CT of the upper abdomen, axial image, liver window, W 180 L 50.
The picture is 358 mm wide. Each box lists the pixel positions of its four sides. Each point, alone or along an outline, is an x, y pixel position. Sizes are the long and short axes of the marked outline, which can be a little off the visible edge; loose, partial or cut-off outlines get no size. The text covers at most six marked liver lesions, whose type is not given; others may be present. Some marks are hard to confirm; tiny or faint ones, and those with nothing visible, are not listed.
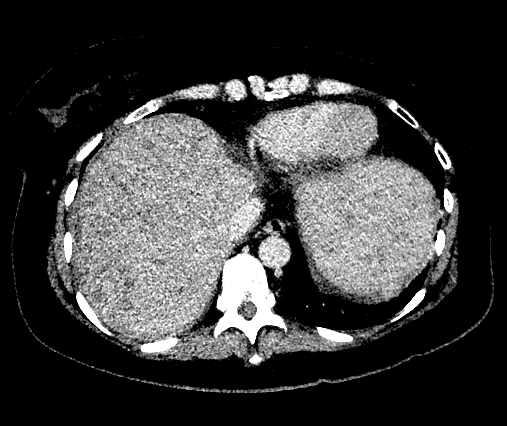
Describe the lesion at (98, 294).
Hypoattenuating lesion in the right lobe, posteriorly, about 0.9 cm. At this size it is too small to characterize.
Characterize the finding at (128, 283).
Hypoattenuating lesion in the right liver lobe, toward the back, about 0.7 cm. It is too small to characterize.